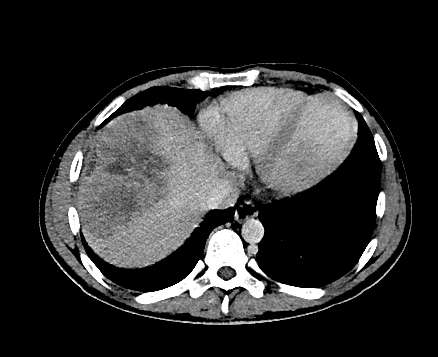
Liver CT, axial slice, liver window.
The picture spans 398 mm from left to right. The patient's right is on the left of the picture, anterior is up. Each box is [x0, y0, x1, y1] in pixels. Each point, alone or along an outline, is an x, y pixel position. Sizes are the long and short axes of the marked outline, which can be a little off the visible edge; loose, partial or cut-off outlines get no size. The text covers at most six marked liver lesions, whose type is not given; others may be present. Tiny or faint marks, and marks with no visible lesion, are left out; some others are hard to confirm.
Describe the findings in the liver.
There is a large hypoattenuating lesion mainly in the right lobe.
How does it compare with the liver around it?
Its attenuation is about 50 HU; the adjacent liver is about 70 HU.
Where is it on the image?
Position: (126, 177).